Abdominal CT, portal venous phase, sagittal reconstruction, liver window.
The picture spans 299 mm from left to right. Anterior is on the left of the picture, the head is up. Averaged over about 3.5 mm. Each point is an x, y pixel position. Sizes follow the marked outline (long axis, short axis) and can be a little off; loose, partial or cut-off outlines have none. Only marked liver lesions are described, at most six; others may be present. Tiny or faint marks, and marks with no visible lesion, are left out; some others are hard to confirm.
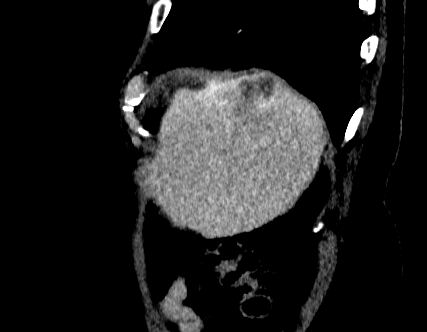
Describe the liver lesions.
Ovoid hypoattenuating lesion in the right liver lobe, about 27 x 17 mm.
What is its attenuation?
It measures about 70 HU against about 115 HU in the liver around it.